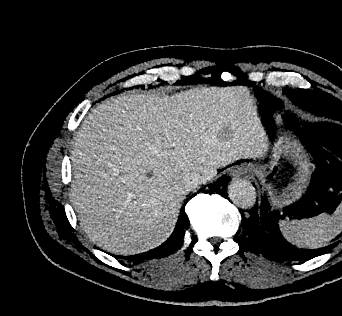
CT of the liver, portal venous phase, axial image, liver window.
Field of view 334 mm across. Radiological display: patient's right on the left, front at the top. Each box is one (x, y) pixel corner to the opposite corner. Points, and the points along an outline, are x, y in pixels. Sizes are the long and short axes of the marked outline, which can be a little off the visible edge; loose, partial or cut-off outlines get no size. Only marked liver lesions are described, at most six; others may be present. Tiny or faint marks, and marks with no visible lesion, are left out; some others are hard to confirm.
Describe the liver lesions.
This slice shows at least two marked liver lesions. (1) Hypoattenuating lesion, 1.7 x 1.4 cm, in the left hepatic lobe, outline 225,126 229,126 231,128 232,137 227,140 221,140 218,138 217,134 219,130. (2) Hypoattenuating lesion, 0.7 cm, in the right lobe, outline 150,171 152,173 152,175 148,177 146,175 146,173. Lesion 2 is too small to characterize.
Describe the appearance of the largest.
Lesion 1 measures about 75 HU against about 100 HU in the liver around it.